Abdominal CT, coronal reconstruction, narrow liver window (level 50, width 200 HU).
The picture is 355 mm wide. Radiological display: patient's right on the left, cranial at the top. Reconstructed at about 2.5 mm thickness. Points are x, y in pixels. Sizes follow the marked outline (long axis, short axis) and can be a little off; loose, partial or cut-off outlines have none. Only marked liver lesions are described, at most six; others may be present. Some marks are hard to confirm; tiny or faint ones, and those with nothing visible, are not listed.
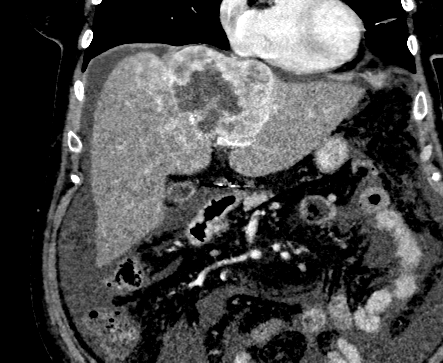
Description: A heterogeneous mass is seen mostly in the left hepatic lobe; it measures about 88 x 71 mm on this plane. It is heterogeneous, ranging from about 15 to 110 HU.
IMPRESSION: Heterogeneous mass, 8.8 cm, mostly in the left hepatic lobe.